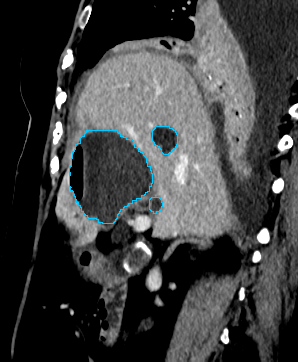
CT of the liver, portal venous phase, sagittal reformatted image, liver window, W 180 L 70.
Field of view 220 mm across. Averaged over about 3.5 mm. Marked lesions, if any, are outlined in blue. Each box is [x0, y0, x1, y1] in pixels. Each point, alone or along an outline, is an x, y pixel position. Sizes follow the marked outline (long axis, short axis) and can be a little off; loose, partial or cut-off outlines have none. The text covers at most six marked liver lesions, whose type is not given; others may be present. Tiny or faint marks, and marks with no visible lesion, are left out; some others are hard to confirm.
- Findings: Three focal liver lesions are marked on this plane. (1) Hypoattenuating lesion, 70 x 60 mm, in the liver, at (107, 173). (2) 21 x 17 mm hypoattenuating lesion in the liver, at (166, 138). (3) 11 x 9 mm hypoattenuating lesion in the liver, at (155, 203).
- Appearance: Lesion 1's attenuation is about 20 HU; the adjacent liver is about 85 HU. It is heterogeneous. It is well circumscribed.
- Impression: Three liver lesions, the largest 7.0 cm on this plane. All are hypoattenuating to the liver.